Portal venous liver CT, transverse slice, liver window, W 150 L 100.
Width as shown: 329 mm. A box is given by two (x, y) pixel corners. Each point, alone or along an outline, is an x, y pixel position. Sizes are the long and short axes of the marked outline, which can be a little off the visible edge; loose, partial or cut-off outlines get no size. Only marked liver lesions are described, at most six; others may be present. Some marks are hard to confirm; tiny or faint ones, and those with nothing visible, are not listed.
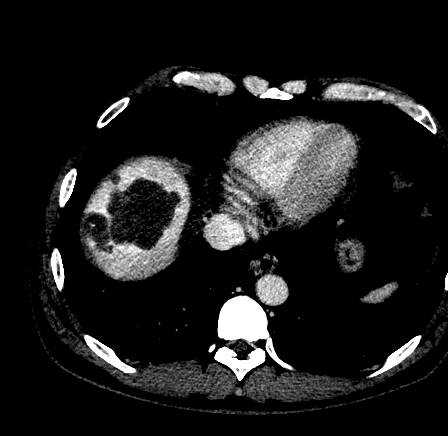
Description: One marked liver lesion appears as two separate parts on this slice. (1a) Large hypoattenuating part mainly in the right lobe, at (138, 215). This slice passes near its upper end. (1b) Hypoattenuating part, in the right liver lobe, at (115, 179). This slice passes near its upper end. Part 1a's attenuation is about 35 HU; the adjacent liver is about 130 HU. Its margin is well defined.